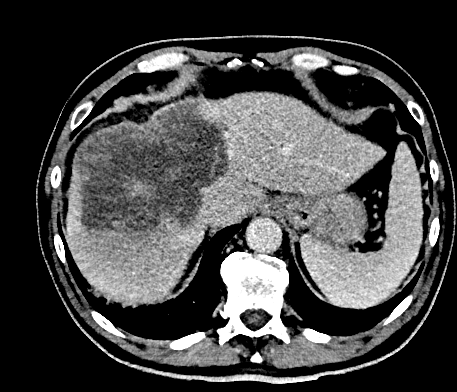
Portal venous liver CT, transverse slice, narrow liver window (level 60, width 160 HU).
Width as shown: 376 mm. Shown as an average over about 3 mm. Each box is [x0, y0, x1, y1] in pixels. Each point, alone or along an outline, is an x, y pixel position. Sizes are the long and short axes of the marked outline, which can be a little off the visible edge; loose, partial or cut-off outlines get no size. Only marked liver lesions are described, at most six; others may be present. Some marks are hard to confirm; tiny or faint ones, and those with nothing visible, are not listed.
Description: This slice shows a hypoattenuating, poorly enhancing mass lesion mostly in the right hepatic lobe, about 14.0 x 10.2 cm. Its attenuation is about 35 HU; the adjacent liver is about 80 HU. Its bounding box is [77, 102, 227, 234].
Conclusion: Hypoattenuating, poorly enhancing mass lesion mostly in the right hepatic lobe, 14.0 cm on this slice.